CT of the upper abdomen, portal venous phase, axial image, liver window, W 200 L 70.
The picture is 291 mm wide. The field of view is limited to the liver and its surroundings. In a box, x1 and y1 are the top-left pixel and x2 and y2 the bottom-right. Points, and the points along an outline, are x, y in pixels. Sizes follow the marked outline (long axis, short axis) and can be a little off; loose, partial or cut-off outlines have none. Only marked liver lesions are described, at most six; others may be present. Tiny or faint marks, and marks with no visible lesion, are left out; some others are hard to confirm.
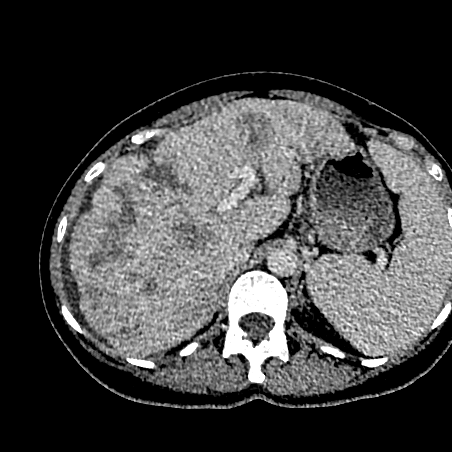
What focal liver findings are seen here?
This slice shows at least six marked areas, which belong to at least three liver lesions. (1a) Lobulated hypoattenuating part in the right hepatic lobe, 62 x 24 mm overall, outline 123,183 136,186 140,193 138,219 136,224 128,231 127,235 131,250 131,257 123,262 115,262 111,264 104,271 95,272 89,268 88,258 98,245 102,233 102,222 113,208 112,189. (2) Hypoattenuating lesion, 28 x 23 mm, in the left hepatic lobe, outline 247,111 262,112 271,121 274,130 274,137 270,145 262,151 256,152 251,150 241,141 237,133 235,123 238,117. (1b) Hypoattenuating part, 28 x 20 mm, in the liver, outline 178,215 186,215 203,224 211,232 212,239 203,248 197,250 180,246 176,242 172,231 173,220. (1c) Hypoattenuating, poorly enhancing part, 33 x 20 mm, in the liver, outline 162,163 171,164 176,169 180,179 188,185 190,189 188,193 176,190 154,191 145,181 143,178 143,172 145,169 152,164. (1d) Hypoattenuating part, in the right lobe, at (94, 294). (3) Hypoattenuating lesion, in the right lobe, at (148, 287). It is larger on the slices below.
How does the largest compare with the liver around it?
Part 1a measures about 65 HU against about 90 HU in the liver around it. It enhances only in part, measuring from about 35 to 95 HU. It could be a cluster of lesions or two adjacent lesions that have merged.